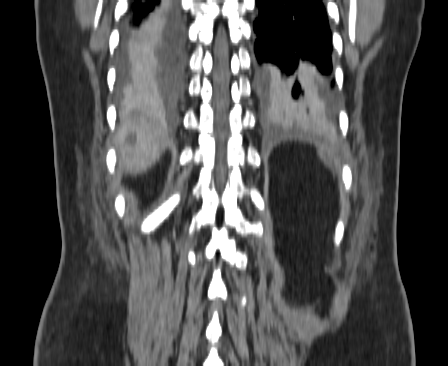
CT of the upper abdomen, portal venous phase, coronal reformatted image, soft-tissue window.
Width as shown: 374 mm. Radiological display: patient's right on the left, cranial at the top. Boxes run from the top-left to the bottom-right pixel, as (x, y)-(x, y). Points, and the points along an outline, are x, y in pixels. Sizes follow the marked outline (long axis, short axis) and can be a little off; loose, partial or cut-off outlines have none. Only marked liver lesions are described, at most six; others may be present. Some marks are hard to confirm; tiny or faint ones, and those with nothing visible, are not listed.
On this image: Round hypoattenuating lesion in the right hepatic lobe, about 11 x 10 mm. It is hypoattenuating to the liver parenchyma by about 60 HU (10 versus 70 HU). Its margin is well defined. Its edge follows (128, 132) (134, 132) (134, 134) (136, 135) (135, 143) (127, 143) (126, 135) (128, 134).
Summary: Round hypoattenuating lesion in the right hepatic lobe, 1.1 cm on this plane.